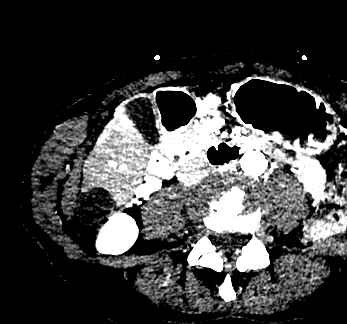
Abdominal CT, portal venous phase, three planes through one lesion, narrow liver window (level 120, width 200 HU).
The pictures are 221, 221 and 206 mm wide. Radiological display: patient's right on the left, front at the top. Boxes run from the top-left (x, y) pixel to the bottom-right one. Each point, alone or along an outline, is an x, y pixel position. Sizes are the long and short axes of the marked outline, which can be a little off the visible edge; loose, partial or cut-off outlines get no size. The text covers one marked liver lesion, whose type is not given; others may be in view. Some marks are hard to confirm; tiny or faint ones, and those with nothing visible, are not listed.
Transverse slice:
This slice shows a hypoattenuating lesion in the right lobe, subcapsular, about 26 by 22 mm. Its attenuation is about 15 HU; the adjacent liver is about 170 HU. It is heterogeneous. Its bounding box is (77, 189) to (111, 224).
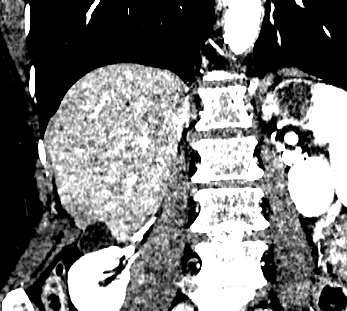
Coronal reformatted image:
24 by 20 mm. It lies within (78, 221) to (112, 252).
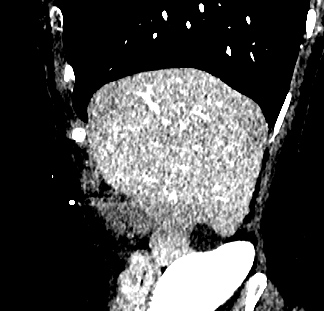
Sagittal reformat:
23 by 19 mm. It lies within (189, 223) to (224, 252).
IMPRESSION: The lesion spans 24 mm transverse, 25 mm anteroposterior and 20 mm craniocaudal, volume about 4.7 mL.